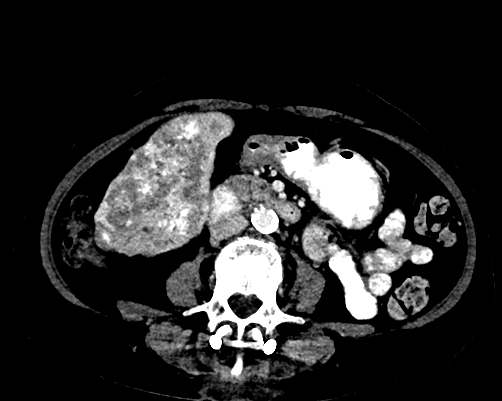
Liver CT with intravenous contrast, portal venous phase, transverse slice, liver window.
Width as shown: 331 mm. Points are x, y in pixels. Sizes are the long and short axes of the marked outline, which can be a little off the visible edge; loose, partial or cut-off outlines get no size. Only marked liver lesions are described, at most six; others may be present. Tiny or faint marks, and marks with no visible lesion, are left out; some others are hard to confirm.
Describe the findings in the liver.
A mass lesion is seen mostly in the right hepatic lobe, subcapsular; it measures about 10.6 x 6.4 cm on this slice.
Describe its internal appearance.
It shows heterogeneous contrast enhancement, from about 80 to 175 HU.